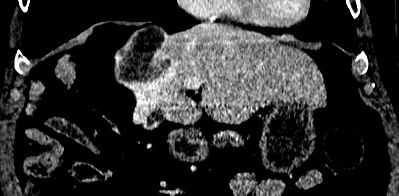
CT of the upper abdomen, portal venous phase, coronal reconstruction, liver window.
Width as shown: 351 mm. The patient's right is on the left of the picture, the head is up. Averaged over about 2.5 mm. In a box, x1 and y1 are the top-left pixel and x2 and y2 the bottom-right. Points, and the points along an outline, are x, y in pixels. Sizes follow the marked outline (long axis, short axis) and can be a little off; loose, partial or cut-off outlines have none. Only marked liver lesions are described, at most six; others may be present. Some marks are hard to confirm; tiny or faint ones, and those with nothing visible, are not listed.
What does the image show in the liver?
There is a lobulated hypoattenuating mass lesion in the liver, measuring about 5.7 x 3.8 cm overall.
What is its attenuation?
It is hypoattenuating to the liver parenchyma by about 85 HU (40 versus 125 HU). It enhances only in part. It may consist of adjoining lesions.
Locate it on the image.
Outline: 152,26 159,28 163,35 163,40 160,46 153,53 153,58 155,60 166,60 167,64 156,77 151,77 150,79 144,81 129,82 120,79 118,76 118,66 121,59 121,52 129,47 135,34.